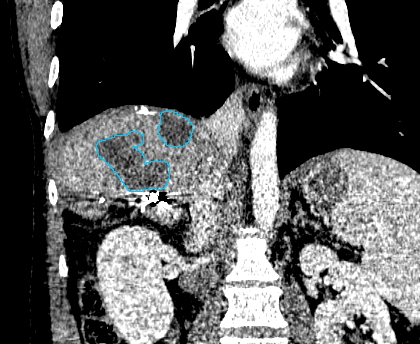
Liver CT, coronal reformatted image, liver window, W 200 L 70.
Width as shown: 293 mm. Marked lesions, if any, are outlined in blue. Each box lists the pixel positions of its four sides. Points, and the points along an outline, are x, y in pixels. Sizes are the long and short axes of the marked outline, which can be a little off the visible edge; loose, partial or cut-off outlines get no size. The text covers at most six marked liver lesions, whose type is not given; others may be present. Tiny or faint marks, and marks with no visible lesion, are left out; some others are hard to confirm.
FINDINGS: This plane shows two marked liver lesions. (1) Lobulated hypoattenuating lesion in the right liver lobe, 5.5 x 3.2 cm overall, at (128, 162). (2) Hypoattenuating lesion, 2.7 x 2.2 cm, in the right lobe, subcapsular, at (176, 131). Lesion 1 is hypoattenuating to the liver parenchyma by about 45 HU (45 versus 90 HU). Its outline is notched, as when neighboring lesions touch.
Conclusion: Multiple liver lesions in the right lobe, up to 5.5 cm here.